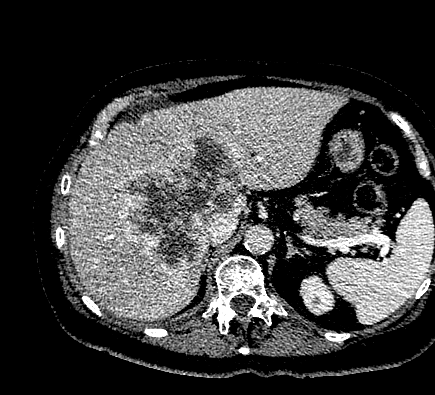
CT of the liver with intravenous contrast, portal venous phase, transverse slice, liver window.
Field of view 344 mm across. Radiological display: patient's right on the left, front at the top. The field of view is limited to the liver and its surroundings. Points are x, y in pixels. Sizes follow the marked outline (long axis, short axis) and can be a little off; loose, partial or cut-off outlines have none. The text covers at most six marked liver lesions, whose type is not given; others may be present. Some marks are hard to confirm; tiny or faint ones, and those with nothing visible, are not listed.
Findings: A lobulated hypoattenuating lesion is seen in the liver; it measures about 108 x 81 mm overall on this slice. It measures about 50 HU against about 100 HU in the liver around it. It is partially enhancing, ranging from about 5 to 100 HU. It could be a cluster of lesions or two adjacent lesions that have merged.
Summary: Lobulated hypoattenuating lesion in the liver, up to 10.8 cm here.